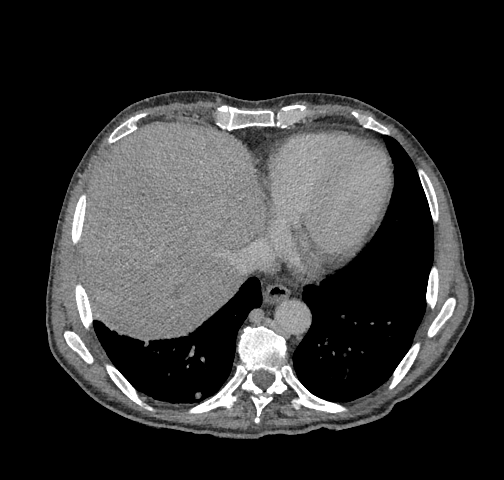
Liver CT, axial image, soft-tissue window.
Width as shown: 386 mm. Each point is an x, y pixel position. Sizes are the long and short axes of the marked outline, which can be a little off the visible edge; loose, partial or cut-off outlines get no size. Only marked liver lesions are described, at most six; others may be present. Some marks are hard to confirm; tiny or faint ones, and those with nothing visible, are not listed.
Description: There is a hypoattenuating focal lesion in the right liver lobe, measuring about 1.1 x 0.9 cm. It is hypoattenuating to the liver parenchyma by about 25 HU (40 versus 65 HU). Position: (177, 292).
Summary: Hypoattenuating focal lesion in the right liver lobe, 1.1 cm on this slice.